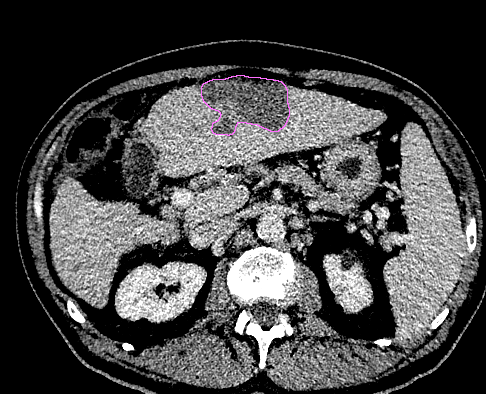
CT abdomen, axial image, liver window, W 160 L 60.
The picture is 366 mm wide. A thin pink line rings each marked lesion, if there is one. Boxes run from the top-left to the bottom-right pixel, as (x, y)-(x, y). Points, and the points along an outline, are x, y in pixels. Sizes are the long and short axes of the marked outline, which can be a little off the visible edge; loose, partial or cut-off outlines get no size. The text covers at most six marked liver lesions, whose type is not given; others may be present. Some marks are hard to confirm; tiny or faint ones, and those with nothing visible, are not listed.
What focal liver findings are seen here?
There is a lobulated hypoattenuating mass in the left liver lobe, subcapsular, measuring about 6.8 x 4.6 cm overall.
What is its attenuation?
It is hypoattenuating to the liver parenchyma by about 40 HU (40 versus 80 HU). It could be a cluster of lesions or two adjacent lesions that have merged.